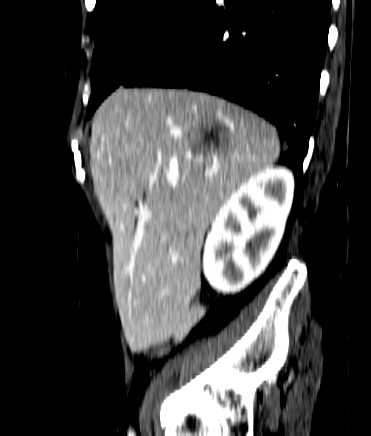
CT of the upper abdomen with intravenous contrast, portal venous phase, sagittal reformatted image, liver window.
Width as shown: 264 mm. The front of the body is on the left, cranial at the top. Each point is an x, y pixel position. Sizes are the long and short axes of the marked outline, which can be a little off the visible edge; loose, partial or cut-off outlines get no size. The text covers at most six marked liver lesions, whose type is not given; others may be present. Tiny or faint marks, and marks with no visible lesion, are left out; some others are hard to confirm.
{"findings": "Hypoattenuating lesion in the right hepatic lobe.", "appearance": "Its attenuation is about 80 HU; the adjacent liver is about 110 HU. It enhances unevenly, from about 40 to 100 HU.", "position": "It lies at (208, 136).", "impression": "Hypoattenuating lesion in the right hepatic lobe."}